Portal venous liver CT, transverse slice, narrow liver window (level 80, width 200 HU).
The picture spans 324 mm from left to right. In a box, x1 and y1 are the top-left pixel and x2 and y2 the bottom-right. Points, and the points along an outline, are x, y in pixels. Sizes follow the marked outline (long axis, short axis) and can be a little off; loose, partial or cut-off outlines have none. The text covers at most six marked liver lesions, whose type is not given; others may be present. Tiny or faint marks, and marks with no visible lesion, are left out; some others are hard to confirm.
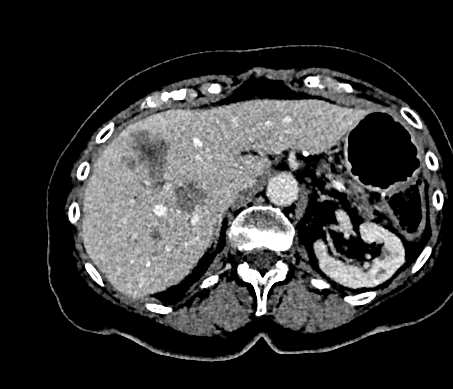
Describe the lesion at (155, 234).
Hypoattenuating lesion in the right lobe, about 8 mm. At this size it is too small to characterize.
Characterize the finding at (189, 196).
Rounded hypoattenuating lesion in the right lobe, about 24 by 22 mm. It measures about 65 HU against about 105 HU in the liver around it.
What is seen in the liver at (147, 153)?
Hypoattenuating lesion in the right lobe. It measures about 65 HU against about 110 HU in the liver around it. It is partially enhancing, ranging from about 35 to 100 HU.